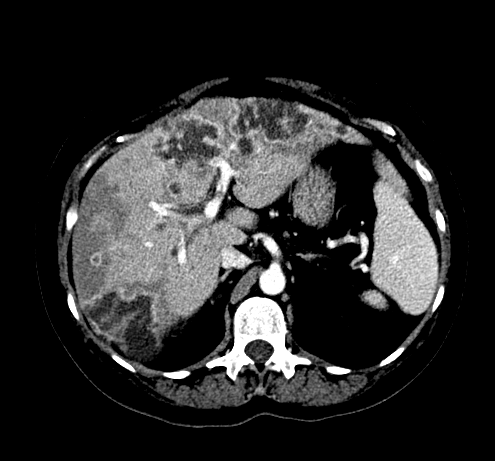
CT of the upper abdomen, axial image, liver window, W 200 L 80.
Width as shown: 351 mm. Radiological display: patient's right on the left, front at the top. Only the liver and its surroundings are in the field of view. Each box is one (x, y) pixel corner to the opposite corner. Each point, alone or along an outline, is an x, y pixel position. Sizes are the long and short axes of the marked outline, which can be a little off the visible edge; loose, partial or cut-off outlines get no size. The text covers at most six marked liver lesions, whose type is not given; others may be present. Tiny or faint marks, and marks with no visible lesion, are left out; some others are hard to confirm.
Description: There are eight marked areas on this slice; they are parts of five liver lesions. (1) Large hypoattenuating mass lesion mainly in the left lobe, subcapsular, at (190, 141). (2a) Hypoattenuating part, 59 x 46 mm, in the right hepatic lobe, posteriorly, outline 130,287 139,287 147,290 162,304 161,307 158,306 153,311 152,328 156,339 156,348 153,357 147,362 131,361 116,351 112,343 95,327 86,313 87,308 94,302 96,298 102,294 109,291 115,291 124,294. (2b) Hypoattenuating part, in the right liver lobe, at (101, 200). (2c) Hypoattenuating part in the right hepatic lobe, at (91, 269). (3) 13 x 11 mm hypoattenuating lesion in the left lobe, outline 242,137 249,138 252,143 252,150 248,154 242,154 237,146 239,139. (4) Hypoattenuating lesion, 8 mm, in the liver, outline 174,183 177,184 180,188 178,193 174,193 170,189 170,186. At this size, lesion 4 is too small to characterize. Lesion 1 is hypoattenuating to the liver parenchyma by about 45 HU (55 versus 100 HU). It is heterogeneous, ranging from about 20 to 110 HU. It may consist of adjoining lesions.
Summary: Multiple liver lesions in both lobes. All are hypoattenuating to the liver.